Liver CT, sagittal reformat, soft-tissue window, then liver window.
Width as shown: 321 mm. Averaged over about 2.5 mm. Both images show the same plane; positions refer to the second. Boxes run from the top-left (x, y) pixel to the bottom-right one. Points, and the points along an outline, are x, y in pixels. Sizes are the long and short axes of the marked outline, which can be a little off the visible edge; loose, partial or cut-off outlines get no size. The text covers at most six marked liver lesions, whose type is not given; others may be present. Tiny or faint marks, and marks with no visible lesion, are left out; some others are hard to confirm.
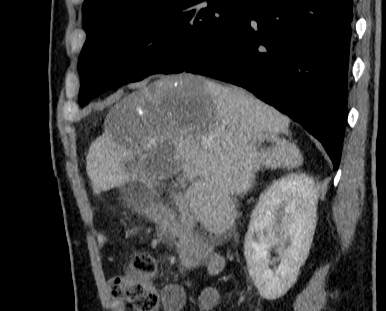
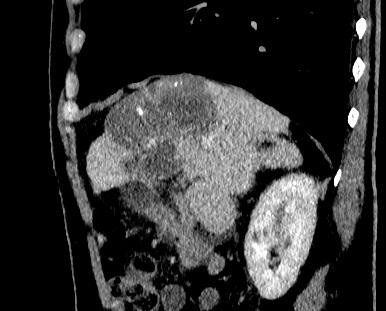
On this image: A hypoattenuating mass is seen mostly in the right hepatic lobe; it measures about 97 by 72 mm overall on this plane. It measures about 40 HU against about 80 HU in the liver around it. Its outline is notched, as when neighboring lesions touch. Outline: 182,75 202,79 205,88 213,97 214,122 201,134 176,137 173,143 179,166 166,176 147,180 136,168 126,166 133,154 114,140 108,130 107,120 115,106 118,106 119,102 126,102 127,97 153,97 164,79.
Summary: Hypoattenuating mass mostly in the right hepatic lobe, up to 9.7 cm here.